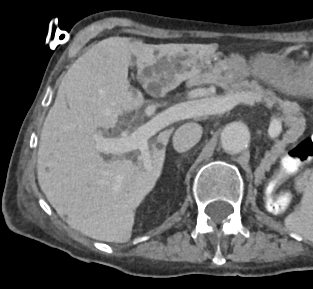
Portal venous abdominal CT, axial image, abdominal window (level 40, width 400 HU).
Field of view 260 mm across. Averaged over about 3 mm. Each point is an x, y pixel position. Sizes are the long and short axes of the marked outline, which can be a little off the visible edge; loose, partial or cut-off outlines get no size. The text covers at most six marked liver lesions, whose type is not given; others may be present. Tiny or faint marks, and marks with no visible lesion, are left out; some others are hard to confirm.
Findings: This slice shows four marked liver lesions. (1) Hypoattenuating mass in the liver, at (163, 68). (2) 6 mm hypoattenuating lesion in the right lobe, at (159, 145). (3) Hypoattenuating lesion, 5 mm, in the right lobe, at (47, 169). (4) Hypoattenuating focal lesion, 3 mm, in the right liver lobe, toward the back, at (65, 216). At this size, lesions 2, 3 and 4 are too small to characterize. Lesion 1 is hypoattenuating to the liver parenchyma by about 50 HU (40 versus 90 HU). It is partially enhancing, ranging from about 15 to 75 HU.
Conclusion: Multiple liver lesions. All are hypoattenuating to the liver.